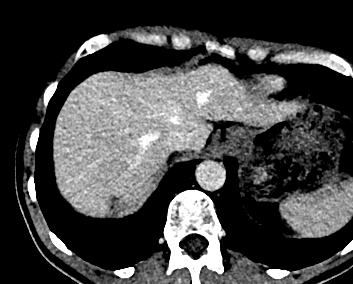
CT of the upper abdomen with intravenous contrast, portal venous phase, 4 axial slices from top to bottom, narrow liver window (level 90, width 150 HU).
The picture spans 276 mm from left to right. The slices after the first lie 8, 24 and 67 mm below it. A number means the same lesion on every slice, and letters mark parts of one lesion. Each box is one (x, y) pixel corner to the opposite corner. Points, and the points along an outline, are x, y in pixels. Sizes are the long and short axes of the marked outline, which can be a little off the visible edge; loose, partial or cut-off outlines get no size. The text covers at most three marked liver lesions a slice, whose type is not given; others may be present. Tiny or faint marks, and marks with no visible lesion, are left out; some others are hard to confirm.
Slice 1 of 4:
(1) An ovoid hypoattenuating lesion is seen in the right lobe, toward the back; it measures about 1.3 x 1.0 cm on this slice. It measures about 70 HU against about 110 HU in the liver around it. Location on the image: (108, 195) to (120, 211).
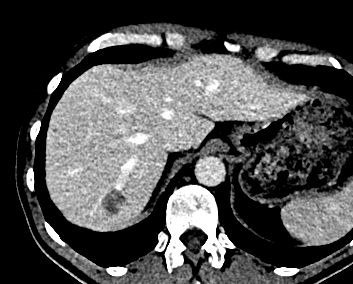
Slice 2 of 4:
(1) There is a hypoattenuating lesion in the right lobe, posteriorly, measuring about 1.9 x 1.6 cm. Its attenuation is about 70 HU; the adjacent liver is about 115 HU. It lies within (102, 191) to (125, 213).
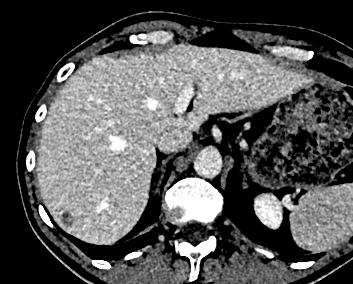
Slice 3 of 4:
(2) A rounded hypoattenuating focal lesion is seen in the right liver lobe, toward the back; it measures about 1.2 x 1.0 cm on this slice. It is hypoattenuating to the liver parenchyma by about 45 HU (70 versus 115 HU). It lies within (60, 212) to (73, 225).
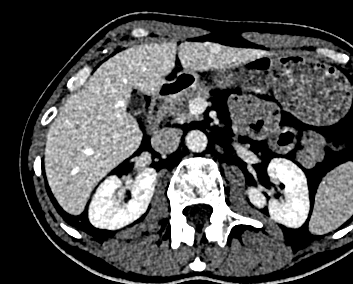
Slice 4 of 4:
(3) Ovoid hyperattenuating lesion in the left liver lobe, about 1.4 x 0.8 cm. It measures about 135 HU against about 115 HU in the liver around it. It lies within (205, 42) to (220, 54).
IMPRESSION: Three liver lesions are marked in the scan in both lobes. The largest is 2.0 x 1.8 x 2.1 cm in extent (transverse x anteroposterior x craniocaudal), about 3.1 mL.